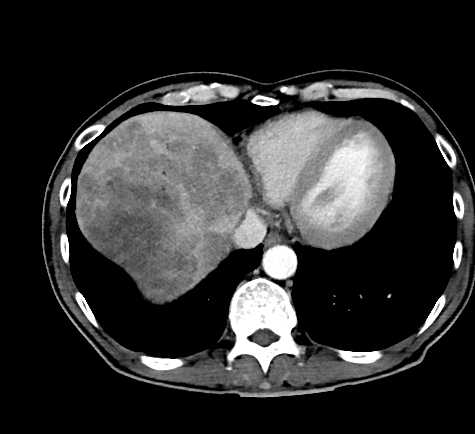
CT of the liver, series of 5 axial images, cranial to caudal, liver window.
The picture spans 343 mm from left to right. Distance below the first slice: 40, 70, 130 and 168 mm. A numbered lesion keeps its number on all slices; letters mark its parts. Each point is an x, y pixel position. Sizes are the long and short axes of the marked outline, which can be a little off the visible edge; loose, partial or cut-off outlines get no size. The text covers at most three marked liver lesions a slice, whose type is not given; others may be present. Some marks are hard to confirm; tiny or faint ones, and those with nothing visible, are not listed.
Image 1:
(1) Large lobulated hypoattenuating lesion in the liver. It is hypoattenuating to the liver parenchyma by about 20 HU (65 versus 85 HU). It could be a cluster of lesions or two adjacent lesions that have merged. Position: (144, 193).
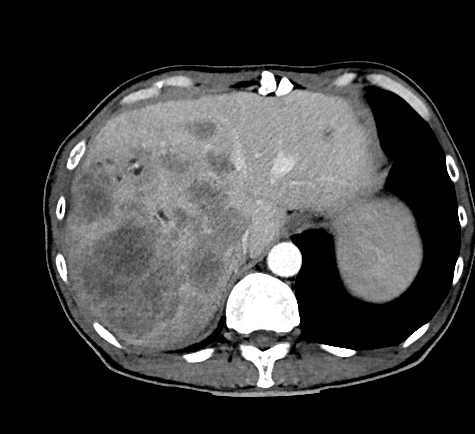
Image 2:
This slice shows four marked areas, which belong to three liver lesions. (1a) Large hypoattenuating part mostly in the right hepatic lobe, at (131, 273). (1b) 42 by 27 mm ovoid hypoattenuating part in the right liver lobe, at (94, 186). (2) 20 by 14 mm hypoattenuating lesion mostly in the left hepatic lobe, at (204, 130). Part 1a is hypoattenuating to the liver parenchyma by about 25 HU (60 versus 85 HU). Its outline is notched, as when neighboring lesions touch.
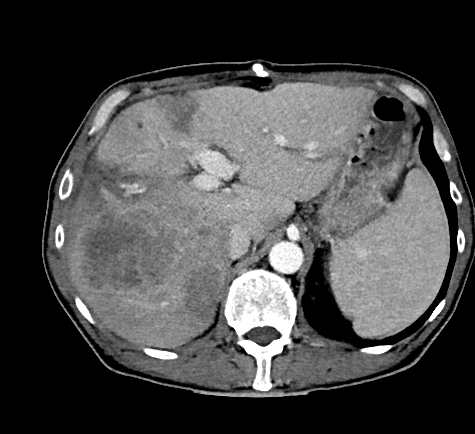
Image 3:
There are at least four marked areas on this slice; they are parts of at least three liver lesions. (1a) Large lobulated hypoattenuating part in the right hepatic lobe, at (138, 250). (1b) Ovoid slightly hypoattenuating part, 40 by 30 mm, mostly in the right hepatic lobe, at (203, 289). (3) Round hypoattenuating mass lesion, 35 by 29 mm, in the liver, at (180, 107). Part 1a's attenuation is about 55 HU; the adjacent liver is about 75 HU. It could be a cluster of lesions or two adjacent lesions that have merged.
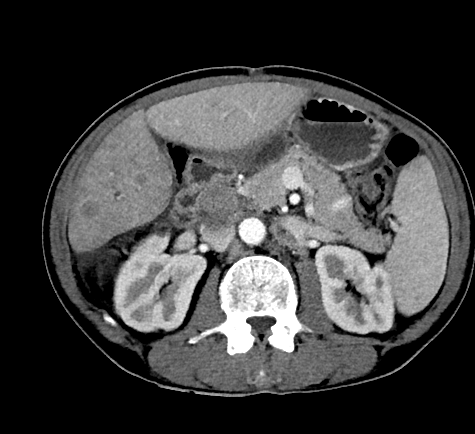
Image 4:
(4) There is a rounded mildly hypoattenuating lesion in the right liver lobe, measuring about 12 by 11 mm. It is hypoattenuating to the liver parenchyma by about 10 HU (60 versus 70 HU). Position: (89, 210).
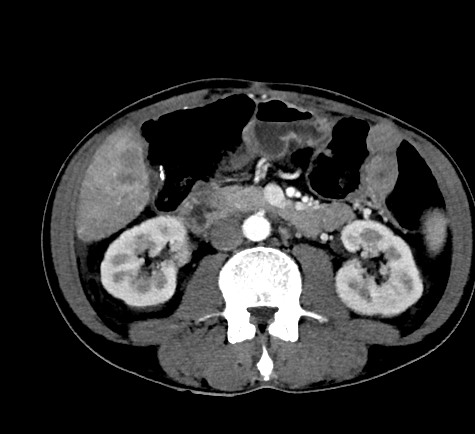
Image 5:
This slice shows two marked liver lesions. (5) 15 by 12 mm slightly hypoattenuating lesion in the right hepatic lobe, at (129, 176). (6) 11 by 9 mm mildly hypoattenuating lesion in the right hepatic lobe, at (130, 157). Lesion 5 measures about 65 HU against about 80 HU in the liver around it.
IMPRESSION: More than 15 liver lesions are marked in the scan in both lobes.